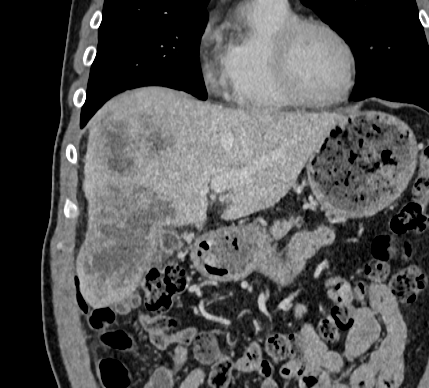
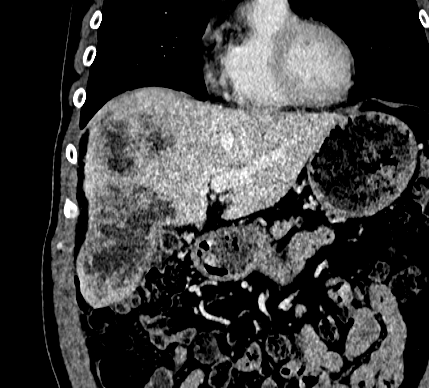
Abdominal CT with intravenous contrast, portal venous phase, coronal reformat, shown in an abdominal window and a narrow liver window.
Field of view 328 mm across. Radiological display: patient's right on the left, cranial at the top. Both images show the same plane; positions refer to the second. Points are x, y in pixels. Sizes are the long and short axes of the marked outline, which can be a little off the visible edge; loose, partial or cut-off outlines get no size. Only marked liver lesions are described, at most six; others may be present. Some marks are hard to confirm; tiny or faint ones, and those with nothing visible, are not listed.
{"findings": "One marked liver lesion appears as two separate parts on this plane. (1a) Hypoattenuating part, 93 by 62 mm, in the right liver lobe, at (127, 222). (1b) Lobulated hypoattenuating part mainly in the right lobe, 61 by 48 mm overall, at (121, 144).", "appearance": "Part 1a is hypoattenuating to the liver parenchyma by about 45 HU (45 versus 90 HU). It is partially enhancing, ranging from about 15 to 80 HU."}